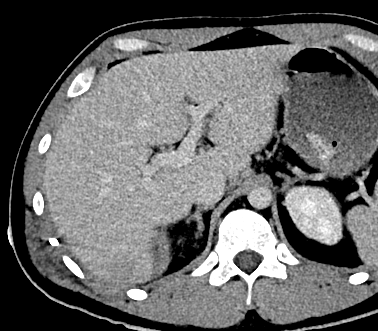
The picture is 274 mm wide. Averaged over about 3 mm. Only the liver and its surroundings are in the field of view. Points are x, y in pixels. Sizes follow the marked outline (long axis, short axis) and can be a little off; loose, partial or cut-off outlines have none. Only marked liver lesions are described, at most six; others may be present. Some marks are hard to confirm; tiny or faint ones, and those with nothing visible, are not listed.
CT of the upper abdomen, axial image, narrow liver window (level 60, width 180 HU).
There is a hypoattenuating lesion in the right liver lobe, posteriorly. It measures about 55 HU against about 80 HU in the liver around it. Location on the image: (159, 247).